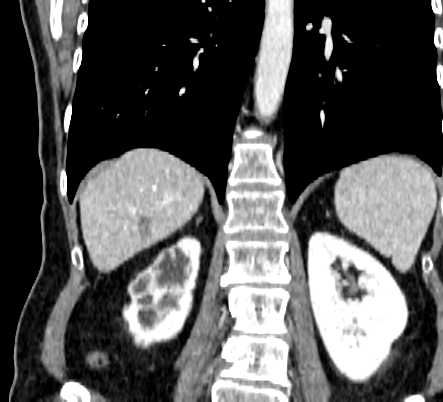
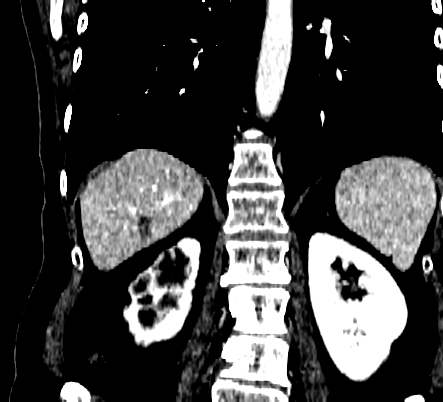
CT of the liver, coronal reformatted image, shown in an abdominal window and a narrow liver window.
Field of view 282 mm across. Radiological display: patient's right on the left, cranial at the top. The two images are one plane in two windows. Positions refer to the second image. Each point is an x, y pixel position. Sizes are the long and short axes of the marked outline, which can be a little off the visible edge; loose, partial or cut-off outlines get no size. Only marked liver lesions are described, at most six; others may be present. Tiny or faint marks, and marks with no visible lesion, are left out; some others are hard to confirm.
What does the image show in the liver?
This plane shows a hypoattenuating focal lesion in the right hepatic lobe, about 14 x 8 mm.
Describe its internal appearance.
It measures about 65 HU against about 130 HU in the liver around it. Its margin is well defined.
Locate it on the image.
It lies at (145, 233).